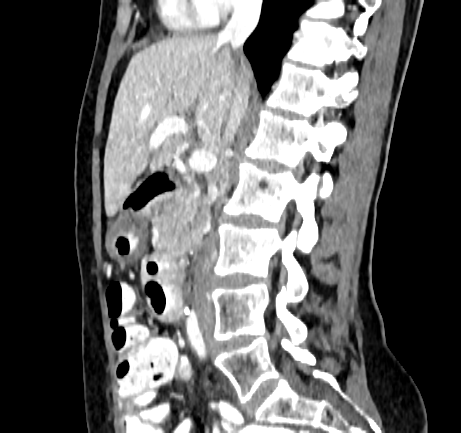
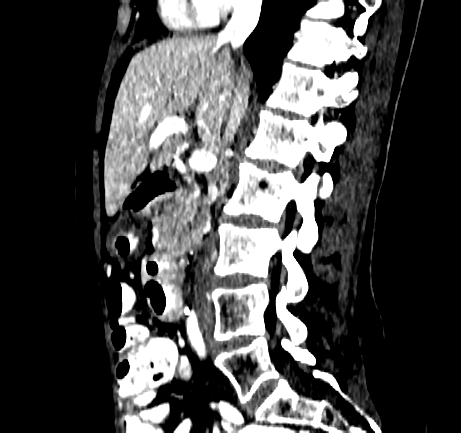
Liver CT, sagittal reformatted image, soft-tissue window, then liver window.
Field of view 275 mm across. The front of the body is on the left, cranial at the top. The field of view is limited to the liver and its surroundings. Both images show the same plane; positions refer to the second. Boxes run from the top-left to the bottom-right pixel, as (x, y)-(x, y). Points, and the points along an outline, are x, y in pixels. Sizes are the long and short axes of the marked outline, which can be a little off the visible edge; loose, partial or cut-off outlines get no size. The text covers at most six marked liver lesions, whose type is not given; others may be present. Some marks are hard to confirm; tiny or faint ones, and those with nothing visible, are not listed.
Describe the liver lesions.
No marked lesion here. Liver attenuation is about 150 HU.